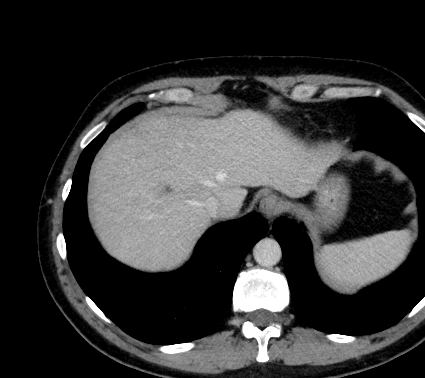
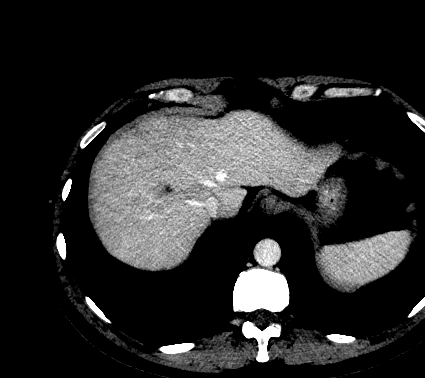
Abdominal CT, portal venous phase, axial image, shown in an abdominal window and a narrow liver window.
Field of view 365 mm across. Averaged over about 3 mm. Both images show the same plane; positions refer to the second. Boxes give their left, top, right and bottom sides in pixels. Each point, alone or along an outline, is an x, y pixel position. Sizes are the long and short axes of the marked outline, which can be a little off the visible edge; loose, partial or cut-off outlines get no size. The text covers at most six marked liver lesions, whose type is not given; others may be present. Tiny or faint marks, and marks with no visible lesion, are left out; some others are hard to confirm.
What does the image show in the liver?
There is a hypoattenuating lesion in the right hepatic lobe. It is larger on the slices below.
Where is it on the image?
Position: (167, 189).